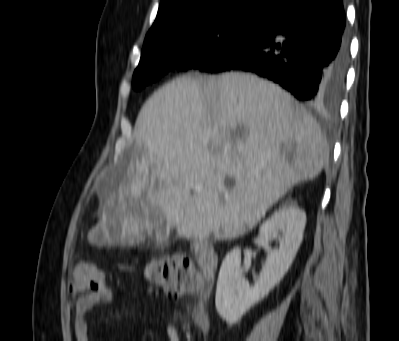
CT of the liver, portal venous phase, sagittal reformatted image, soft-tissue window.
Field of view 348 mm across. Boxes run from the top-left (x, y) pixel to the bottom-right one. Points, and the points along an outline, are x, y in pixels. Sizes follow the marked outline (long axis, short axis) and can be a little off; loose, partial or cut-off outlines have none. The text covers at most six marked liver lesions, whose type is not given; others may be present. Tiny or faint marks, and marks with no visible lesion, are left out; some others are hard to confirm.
This plane shows at least five marked areas, which belong to at least four liver lesions. (1a) Large hypoattenuating part, in the liver, at (132, 205). (1b) Hypoattenuating part, mostly in the right hepatic lobe, at (236, 136). (2) Lobulated hypoattenuating lesion, in the right hepatic lobe, posteriorly, at (289, 151). (3) Hypoattenuating lesion, 1.3 x 1.0 cm, in the right liver lobe, outline 226,175 230,175 231,178 234,178 235,182 233,188 227,188 227,186 225,185 224,178 226,177. (4) Hypoattenuating focal lesion, 0.6 cm, in the right lobe, outline 244,223 248,223 248,228 244,228. At this size, lesion 4 is too small to characterize. Part 1a's attenuation is about 50 HU; the adjacent liver is about 85 HU. It is partially enhancing, ranging from about 20 to 85 HU. It could be a cluster of lesions or two adjacent lesions that have merged.